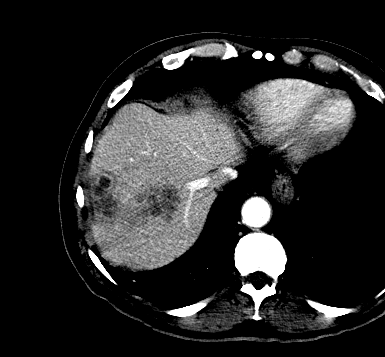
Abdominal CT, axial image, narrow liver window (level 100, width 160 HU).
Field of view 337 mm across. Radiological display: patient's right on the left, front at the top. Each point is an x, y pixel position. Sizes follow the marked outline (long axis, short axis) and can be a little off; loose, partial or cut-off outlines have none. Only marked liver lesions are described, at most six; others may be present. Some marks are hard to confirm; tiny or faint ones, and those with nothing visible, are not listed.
Description: Two marked liver lesions are seen on this slice. (1) Hypoattenuating mass, 47 by 34 mm, in the right liver lobe, at (163, 200). (2) Ovoid hypoattenuating mass lesion, in the right lobe, at (102, 204). It is larger on the slices below. Lesion 1's attenuation is about 70 HU; the adjacent liver is about 105 HU.
Impression: Multiple liver lesions in the right lobe, up to 4.7 cm here.